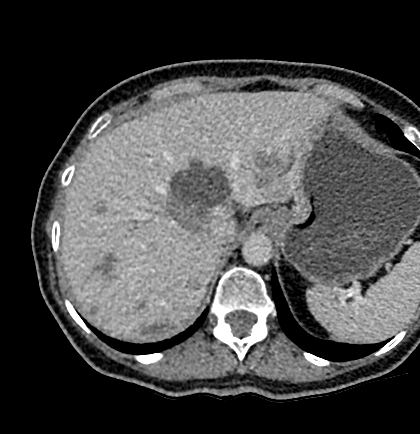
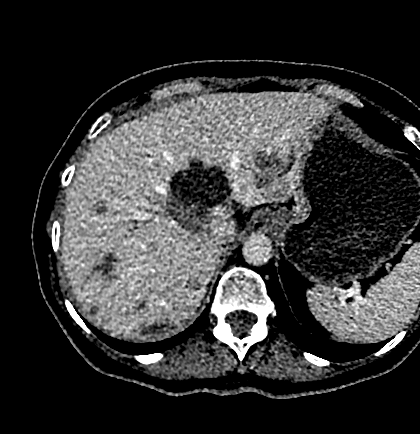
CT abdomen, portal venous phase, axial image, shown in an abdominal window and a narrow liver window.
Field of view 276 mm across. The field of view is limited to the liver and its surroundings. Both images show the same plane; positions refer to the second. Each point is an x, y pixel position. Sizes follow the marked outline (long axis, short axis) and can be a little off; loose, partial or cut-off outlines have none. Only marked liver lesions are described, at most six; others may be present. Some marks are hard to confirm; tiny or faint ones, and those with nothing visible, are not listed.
At least six marked liver lesions are seen on this slice. (1) Hypoattenuating mass lesion, 5.1 x 4.0 cm, in the liver, at (195, 192). (2) Hypoattenuating focal lesion, mostly in the left hepatic lobe, at (268, 167). (3) Round poorly enhancing, hypoattenuating lesion, 1.8 x 1.6 cm, in the right lobe, at (105, 269). (4) 1.8 x 0.9 cm poorly enhancing, hypoattenuating lesion in the right hepatic lobe, posteriorly, abutting the liver capsule, at (157, 329). (5) Hypoattenuating lesion in the right lobe, at (99, 208). It is larger on the slices above. (6) Hypoattenuating lesion in the liver, at (194, 284). Lesion 1 is hypoattenuating to the liver parenchyma by about 80 HU (25 versus 105 HU). It is partially enhancing, ranging from about -5 to 70 HU. It is well circumscribed.